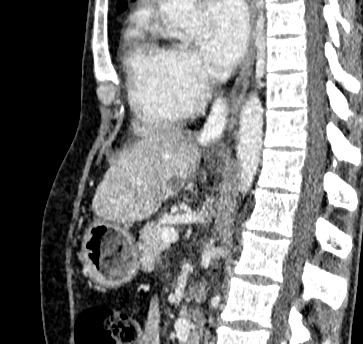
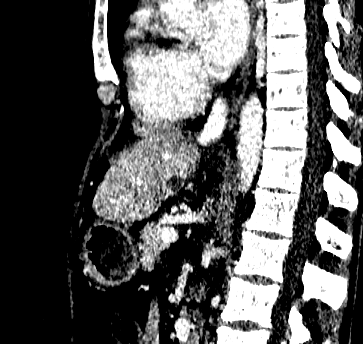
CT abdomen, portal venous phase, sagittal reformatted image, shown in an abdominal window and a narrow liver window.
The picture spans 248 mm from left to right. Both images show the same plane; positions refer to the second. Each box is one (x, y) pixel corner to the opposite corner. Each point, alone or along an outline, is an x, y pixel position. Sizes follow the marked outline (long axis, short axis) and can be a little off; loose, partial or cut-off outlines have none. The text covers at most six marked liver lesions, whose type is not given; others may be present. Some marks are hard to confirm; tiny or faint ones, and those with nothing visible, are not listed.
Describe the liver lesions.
Rounded poorly enhancing, hypoattenuating lesion in the liver, about 1.1 x 1.0 cm.
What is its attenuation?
Its attenuation is about 45 HU; the adjacent liver is about 110 HU.
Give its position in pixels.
Outline: 173,176 180,178 181,185 179,188 172,189 167,185 167,180.